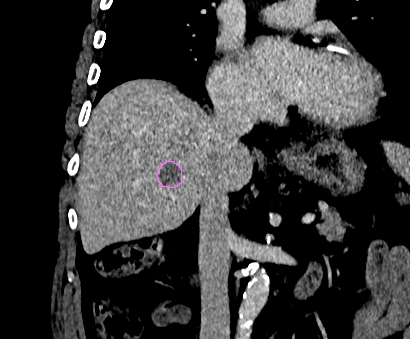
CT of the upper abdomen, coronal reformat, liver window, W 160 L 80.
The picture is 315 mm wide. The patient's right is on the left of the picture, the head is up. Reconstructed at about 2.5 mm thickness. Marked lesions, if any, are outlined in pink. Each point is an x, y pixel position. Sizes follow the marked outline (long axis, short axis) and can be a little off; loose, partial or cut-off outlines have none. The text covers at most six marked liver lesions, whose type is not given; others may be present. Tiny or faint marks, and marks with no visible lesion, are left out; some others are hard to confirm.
A rounded hypoattenuating lesion is seen in the right liver lobe; it measures about 20 x 18 mm on this plane. It is hypoattenuating to the liver parenchyma by about 35 HU (55 versus 90 HU).